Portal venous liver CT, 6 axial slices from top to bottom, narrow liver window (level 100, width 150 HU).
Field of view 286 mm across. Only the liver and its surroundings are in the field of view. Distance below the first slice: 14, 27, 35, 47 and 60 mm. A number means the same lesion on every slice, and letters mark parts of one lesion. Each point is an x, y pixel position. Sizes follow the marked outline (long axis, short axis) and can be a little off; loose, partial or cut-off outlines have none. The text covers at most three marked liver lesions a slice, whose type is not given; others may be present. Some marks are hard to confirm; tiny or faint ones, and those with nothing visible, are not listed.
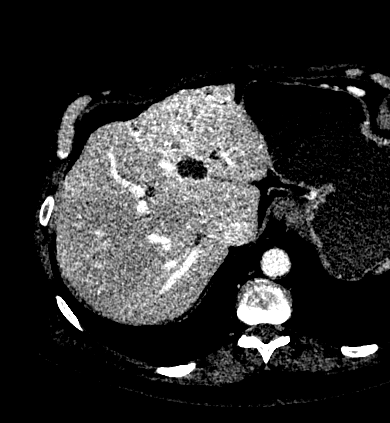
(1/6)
(1) Oval hypoattenuating focal lesion in the liver, about 2.2 x 1.4 cm. It is hypoattenuating to the liver parenchyma by about 95 HU (30 versus 125 HU). It is well circumscribed.
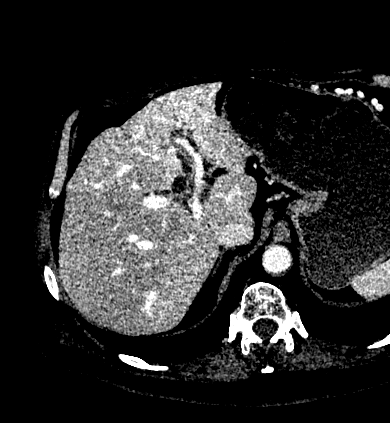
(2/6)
(2) A hypoattenuating focal lesion is seen in the liver; it measures about 1.2 x 1.0 cm on this slice. It is hypoattenuating to the liver parenchyma by about 85 HU (25 versus 110 HU). Position: (179, 185).
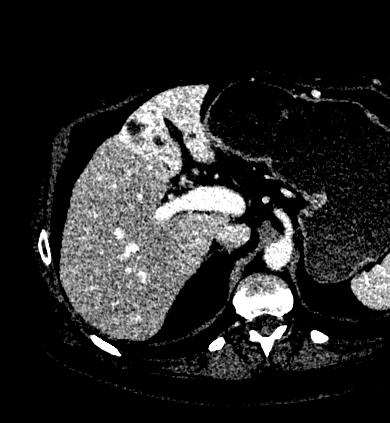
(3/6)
This slice shows two marked areas that join into one lesion outside it. (3a) Hypoattenuating part in the right liver lobe, toward the front, at (135, 129). This slice passes near its upper end. (3b) Hypoattenuating part, in the liver, at (157, 140). It is larger on the slices below.
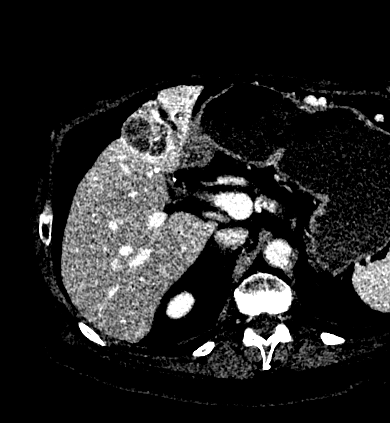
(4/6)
(3) This slice shows a rounded hypoattenuating mass lesion in the liver, about 3.5 x 3.0 cm. Its attenuation is about 70 HU; the adjacent liver is about 120 HU. It enhances only in part, measuring from about 35 to 130 HU.
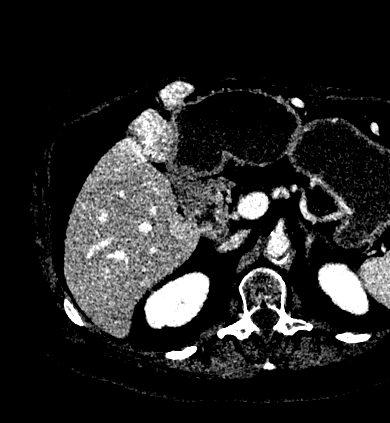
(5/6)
(3) There is a lesion in the right hepatic lobe, toward the front. It is larger on the slices above. It lies at (133, 133).
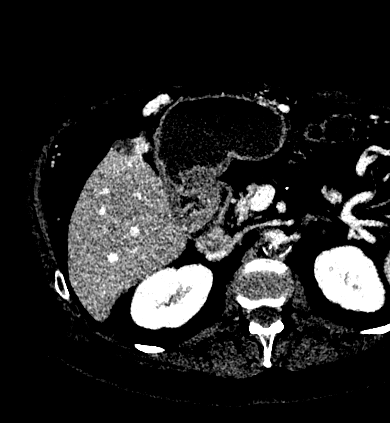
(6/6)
(4) This slice shows a hypoattenuating, poorly enhancing lesion in the right lobe, anteriorly, about 1.6 x 1.3 cm. Its attenuation is about 55 HU; the adjacent liver is about 120 HU.
Impression: These slices show four marked liver lesions.